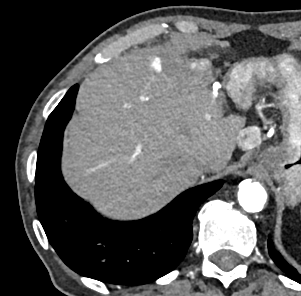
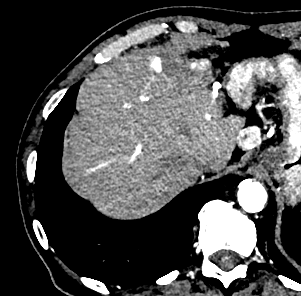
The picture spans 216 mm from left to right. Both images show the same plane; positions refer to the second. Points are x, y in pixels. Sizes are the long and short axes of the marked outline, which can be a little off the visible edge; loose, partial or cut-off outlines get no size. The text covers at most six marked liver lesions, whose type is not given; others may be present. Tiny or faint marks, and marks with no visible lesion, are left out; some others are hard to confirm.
CT abdomen, axial slice, soft-tissue window, then liver window.
Findings: This slice shows two marked liver lesions. (1) 12 by 8 mm hyperattenuating lesion in the liver, at (157, 62). (2) Hyperattenuating lesion in the left hepatic lobe, at (193, 66). Lesion 1's attenuation is about 225 HU; the adjacent liver is about 65 HU.
IMPRESSION: Multiple liver lesions.